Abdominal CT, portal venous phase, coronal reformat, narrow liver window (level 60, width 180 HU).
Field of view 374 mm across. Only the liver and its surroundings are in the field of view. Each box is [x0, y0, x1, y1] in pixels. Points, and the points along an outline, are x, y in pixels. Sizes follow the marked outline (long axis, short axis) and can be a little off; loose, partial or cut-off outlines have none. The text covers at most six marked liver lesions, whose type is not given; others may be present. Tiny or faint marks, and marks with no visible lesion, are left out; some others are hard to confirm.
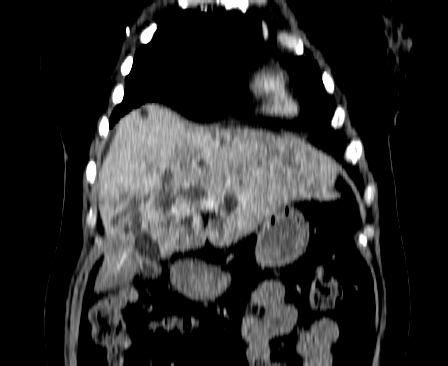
On this image: There are at least five marked areas on this plane; they are parts of at least three liver lesions. (1a) Large hypoattenuating part, in the liver, at (176, 206). (1b) Hypoattenuating part in the left lobe, at (216, 229). (2) 18 by 13 mm hypoattenuating lesion in the left hepatic lobe, outline 225,195 235,195 237,201 236,209 234,210 234,212 231,212 230,215 226,215 226,213 223,212 223,210 221,209 221,204 222,201 224,200. (1c) 10 by 8 mm hypoattenuating part in the left lobe, outline 196,159 203,159 206,167 197,167. (3) Hypoattenuating focal lesion, 9 by 7 mm, in the liver, subcapsular, outline 140,108 144,108 144,110 146,111 147,116 145,116 144,119 143,116 140,116 139,113. Part 1a is hypoattenuating to the liver parenchyma by about 25 HU (50 versus 75 HU). It is partially enhancing, ranging from about 10 to 90 HU. Its outline is notched, as when neighboring lesions touch.
Summary: Multiple liver lesions. All are hypoattenuating to the liver.